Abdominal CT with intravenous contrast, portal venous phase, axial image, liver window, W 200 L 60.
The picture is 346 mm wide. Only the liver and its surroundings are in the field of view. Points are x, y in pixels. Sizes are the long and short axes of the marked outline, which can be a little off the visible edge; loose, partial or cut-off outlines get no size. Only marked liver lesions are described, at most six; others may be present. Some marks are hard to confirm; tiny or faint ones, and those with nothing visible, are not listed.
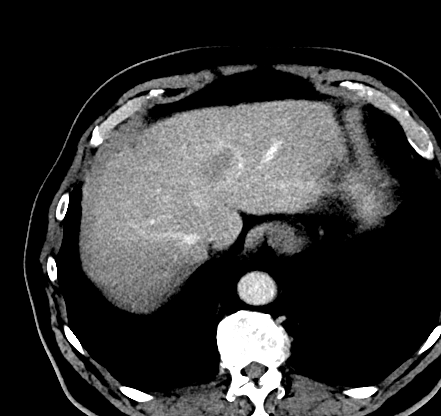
Description: A hypoattenuating focal lesion is seen in the left liver lobe. It is hypoattenuating to the liver parenchyma by about 25 HU (70 versus 95 HU). Position: (214, 169).
Conclusion: Hypoattenuating focal lesion in the left liver lobe on this slice.